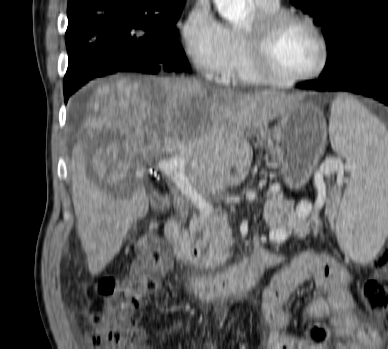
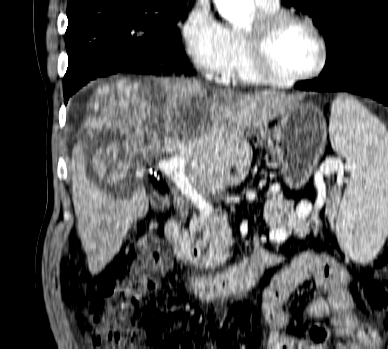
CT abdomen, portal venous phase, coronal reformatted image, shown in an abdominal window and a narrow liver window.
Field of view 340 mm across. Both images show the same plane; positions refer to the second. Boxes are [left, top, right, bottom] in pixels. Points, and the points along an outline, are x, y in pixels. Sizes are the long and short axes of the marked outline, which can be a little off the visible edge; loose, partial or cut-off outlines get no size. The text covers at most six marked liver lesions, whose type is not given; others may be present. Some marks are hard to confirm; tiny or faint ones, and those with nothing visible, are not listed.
FINDINGS: Two marked liver lesions are seen on this plane. (1) Large hypoattenuating lesion, mostly in the right hepatic lobe, at (119, 137). (2) Hypoattenuating lesion, 10 by 7 mm, in the liver, within [229, 166, 236, 176]. Lesion 1's attenuation is about 55 HU; the adjacent liver is about 80 HU. It enhances only in part, measuring from about 30 to 85 HU. Its outline is notched, as when neighboring lesions touch.
Summary: Multiple liver lesions.